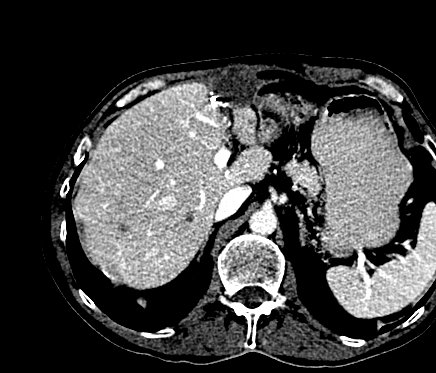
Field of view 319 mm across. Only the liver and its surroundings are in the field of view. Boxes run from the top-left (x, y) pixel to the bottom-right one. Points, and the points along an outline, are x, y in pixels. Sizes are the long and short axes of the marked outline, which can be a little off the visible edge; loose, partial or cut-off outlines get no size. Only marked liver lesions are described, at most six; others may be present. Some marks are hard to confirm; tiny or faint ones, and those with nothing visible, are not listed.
CT abdomen, portal venous phase, transverse slice, liver window, W 150 L 80.
Findings: Two marked liver lesions are seen on this slice. (1) 6 mm hypoattenuating lesion in the right lobe, outline 122,224 125,225 127,228 125,231 121,231 119,229 120,225. (2) 6 mm hypoattenuating focal lesion in the right hepatic lobe, outline 188,214 192,216 191,221 188,221 186,219 186,216. At this size, both are too small to characterize.
IMPRESSION: Multiple liver lesions in the right lobe, up to 6 mm here.